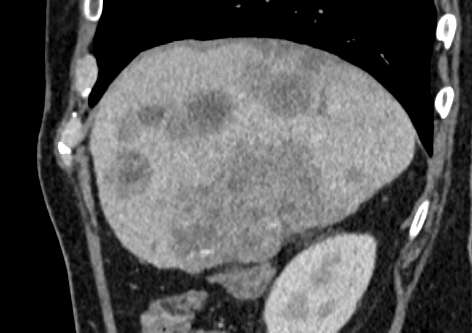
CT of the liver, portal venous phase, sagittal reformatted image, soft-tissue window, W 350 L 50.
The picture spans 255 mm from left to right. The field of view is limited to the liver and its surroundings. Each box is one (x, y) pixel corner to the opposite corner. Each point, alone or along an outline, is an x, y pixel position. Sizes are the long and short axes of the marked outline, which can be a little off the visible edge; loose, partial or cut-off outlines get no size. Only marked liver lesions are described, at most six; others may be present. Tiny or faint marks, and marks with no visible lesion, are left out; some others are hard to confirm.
Findings: There are at least five marked areas on this plane; they are parts of at least three liver lesions. (1a) Hypoattenuating part, 96 x 65 mm, in the right hepatic lobe, subcapsular, within (169, 139) to (344, 267). (2) Poorly enhancing, hypoattenuating lesion, 47 x 41 mm, in the right lobe, subcapsular, within (242, 43) to (327, 117). (1b) Lobulated hypoattenuating part, 65 x 27 mm overall, in the right liver lobe, within (118, 89) to (232, 143). (1c) Rounded hypoattenuating part, 28 x 25 mm, in the right hepatic lobe, anteriorly, within (103, 150) to (151, 199). (3) Hypoattenuating lesion, 9 mm, in the right hepatic lobe, posteriorly, within (346, 166) to (362, 182). Part 1a is hypoattenuating to the liver parenchyma by about 35 HU (65 versus 100 HU). It enhances unevenly, from about 40 to 95 HU.
Conclusion: Multiple liver lesions in the right lobe, up to 9.6 cm here. All are hypoattenuating to the liver.